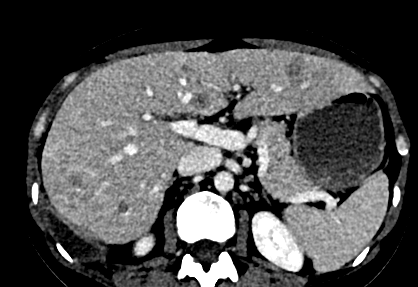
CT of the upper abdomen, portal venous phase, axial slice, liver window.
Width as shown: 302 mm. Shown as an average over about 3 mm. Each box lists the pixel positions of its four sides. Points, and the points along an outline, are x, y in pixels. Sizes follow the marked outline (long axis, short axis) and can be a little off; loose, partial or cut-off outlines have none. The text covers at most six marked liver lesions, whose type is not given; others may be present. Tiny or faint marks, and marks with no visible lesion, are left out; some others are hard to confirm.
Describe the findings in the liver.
At least four marked liver lesions are seen on this slice. (1) Oval hypoattenuating lesion, 15 by 10 mm, in the left liver lobe, within left=288, top=57, right=302, bottom=76. (2) Round hypoattenuating lesion, 13 by 12 mm, in the left lobe, within left=192, top=93, right=208, bottom=108. (3) 8 mm hypoattenuating focal lesion in the right lobe, toward the back, within left=118, top=202, right=127, bottom=211. (4) Hypoattenuating focal lesion, in the right liver lobe, at (75, 180). Lesion 3 is too small to characterize.
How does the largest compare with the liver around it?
Lesion 1's attenuation is about 75 HU; the adjacent liver is about 100 HU.